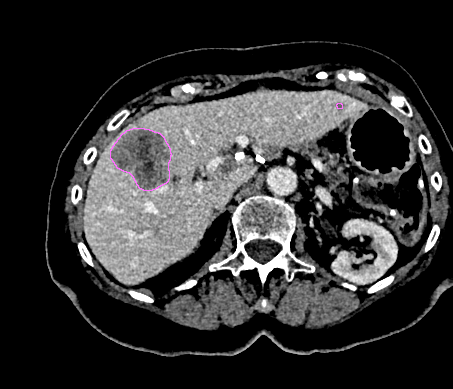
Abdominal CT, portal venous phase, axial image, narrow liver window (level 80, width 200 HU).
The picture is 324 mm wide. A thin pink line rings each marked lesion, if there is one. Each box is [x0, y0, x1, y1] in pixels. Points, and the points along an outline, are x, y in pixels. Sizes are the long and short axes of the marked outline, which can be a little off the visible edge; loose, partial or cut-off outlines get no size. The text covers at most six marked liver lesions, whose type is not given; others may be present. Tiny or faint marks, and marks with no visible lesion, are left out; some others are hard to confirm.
Description: This slice shows two marked liver lesions. (1) Hypoattenuating lesion, 46 by 37 mm, in the right hepatic lobe, at (145, 154). (2) 4 mm hypoattenuating lesion in the left lobe, at (339, 105). Lesion 2 is too small to characterize. Lesion 1 measures about 65 HU against about 105 HU in the liver around it.
IMPRESSION: Two liver lesions in both lobes, the largest 4.6 cm on this slice.